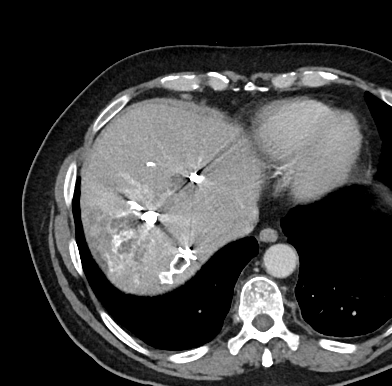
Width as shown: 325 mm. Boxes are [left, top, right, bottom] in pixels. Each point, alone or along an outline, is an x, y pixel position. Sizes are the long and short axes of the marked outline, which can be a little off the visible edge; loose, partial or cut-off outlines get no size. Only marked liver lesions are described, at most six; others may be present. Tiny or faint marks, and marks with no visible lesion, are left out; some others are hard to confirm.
CT abdomen with intravenous contrast, portal venous phase, axial image, abdominal window (level 50, width 400 HU).
This slice shows two marked liver lesions. (1) Large heterogeneous mass in the right lobe, at (143, 248). (2) Hypoattenuating, poorly enhancing lesion, 1.3 x 1.0 cm, in the liver, within [172, 176, 183, 190]. A markedly hyperattenuating focus of over 1000 HU lies within lesion 1 at (187, 254).